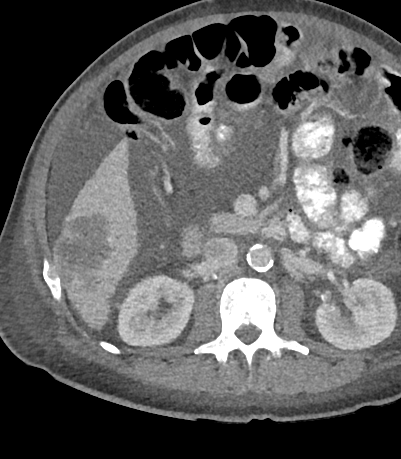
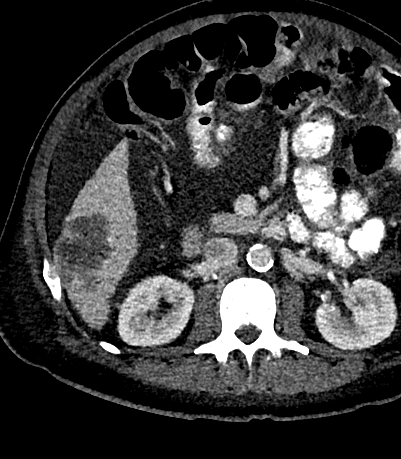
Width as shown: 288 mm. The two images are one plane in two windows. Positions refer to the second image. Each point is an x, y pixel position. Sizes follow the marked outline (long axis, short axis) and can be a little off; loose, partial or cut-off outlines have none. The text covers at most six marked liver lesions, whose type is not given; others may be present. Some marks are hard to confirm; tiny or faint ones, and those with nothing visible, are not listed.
Portal venous CT of the liver, transverse slice, soft-tissue window, then liver window.
FINDINGS: Hypoattenuating, poorly enhancing mass in the right liver lobe, about 5.5 x 3.9 cm. It measures about 50 HU against about 105 HU in the liver around it.
IMPRESSION: Hypoattenuating, poorly enhancing mass, 5.5 cm, in the right liver lobe.